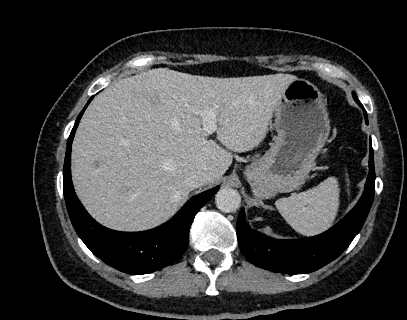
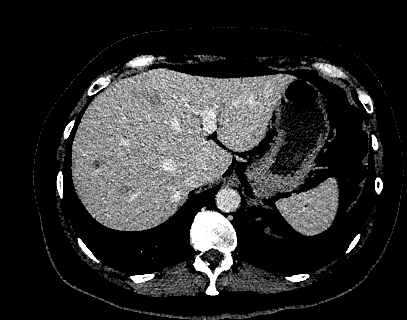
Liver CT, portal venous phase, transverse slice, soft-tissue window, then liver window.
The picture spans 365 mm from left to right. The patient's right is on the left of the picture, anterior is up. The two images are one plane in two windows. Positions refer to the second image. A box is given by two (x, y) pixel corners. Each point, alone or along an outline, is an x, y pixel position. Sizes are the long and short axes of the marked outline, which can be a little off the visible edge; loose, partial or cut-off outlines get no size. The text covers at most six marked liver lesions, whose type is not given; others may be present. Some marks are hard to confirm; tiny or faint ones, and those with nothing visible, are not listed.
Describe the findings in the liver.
There is a hypoattenuating lesion in the right hepatic lobe, measuring about 9 mm. At this size it is too small to characterize.
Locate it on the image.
Its bounding box is (92, 160)-(101, 167).